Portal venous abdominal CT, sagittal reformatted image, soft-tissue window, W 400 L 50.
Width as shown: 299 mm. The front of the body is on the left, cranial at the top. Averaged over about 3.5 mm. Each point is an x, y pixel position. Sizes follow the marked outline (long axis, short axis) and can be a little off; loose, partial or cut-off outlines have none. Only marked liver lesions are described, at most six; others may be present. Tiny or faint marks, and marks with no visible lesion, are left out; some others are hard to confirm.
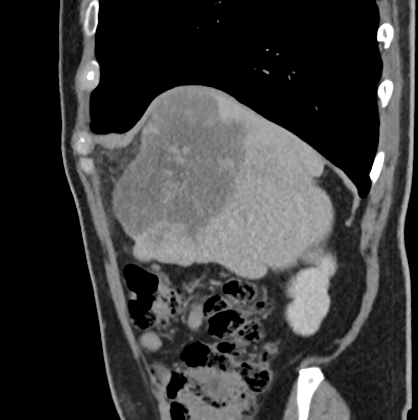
FINDINGS: There is a large hypoattenuating, poorly enhancing lesion in the right hepatic lobe, subcapsular. Its attenuation is about 50 HU; the adjacent liver is about 100 HU. It lies at (205, 155).
Impression: Large hypoattenuating, poorly enhancing lesion in the right hepatic lobe on this plane.